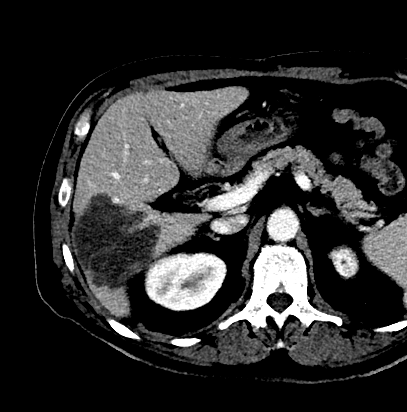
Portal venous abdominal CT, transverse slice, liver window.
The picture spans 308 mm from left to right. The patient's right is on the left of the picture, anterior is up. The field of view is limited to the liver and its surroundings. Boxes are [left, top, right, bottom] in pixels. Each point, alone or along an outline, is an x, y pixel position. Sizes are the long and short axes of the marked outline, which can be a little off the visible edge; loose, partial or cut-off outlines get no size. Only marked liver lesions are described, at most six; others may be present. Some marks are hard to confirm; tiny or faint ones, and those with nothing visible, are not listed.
Rounded hypoattenuating lesion in the right lobe, about 72 by 69 mm. It is hypoattenuating to the liver parenchyma by about 60 HU (30 versus 90 HU). Its bounding box is [70, 194, 159, 287].